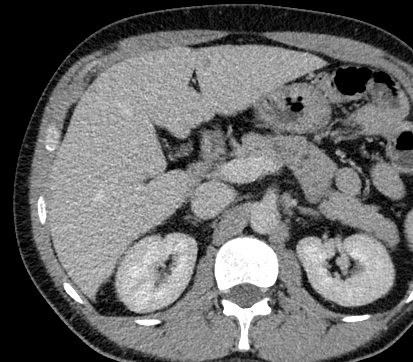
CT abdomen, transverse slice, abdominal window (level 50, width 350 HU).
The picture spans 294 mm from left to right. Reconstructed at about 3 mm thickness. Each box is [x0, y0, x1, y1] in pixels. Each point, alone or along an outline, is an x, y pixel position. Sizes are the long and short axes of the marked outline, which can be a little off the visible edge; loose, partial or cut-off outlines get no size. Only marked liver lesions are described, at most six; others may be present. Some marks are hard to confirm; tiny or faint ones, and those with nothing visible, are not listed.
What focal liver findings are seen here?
There is a hypoattenuating lesion in the left lobe, measuring about 6 mm. It is too small to characterize.
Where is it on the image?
Outline: 206,58 210,61 207,66 205,66 203,63 203,60.